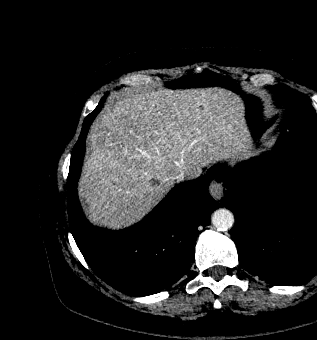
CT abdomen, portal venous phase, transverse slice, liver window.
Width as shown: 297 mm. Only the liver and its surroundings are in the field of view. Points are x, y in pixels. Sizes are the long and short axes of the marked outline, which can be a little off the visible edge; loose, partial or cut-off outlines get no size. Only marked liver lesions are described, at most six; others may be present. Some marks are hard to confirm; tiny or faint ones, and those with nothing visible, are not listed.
This slice shows two marked liver lesions. (1) Oval hypoattenuating, poorly enhancing focal lesion, 10 by 7 mm, in the liver, at (154, 182). (2) Hypoattenuating focal lesion, 4 mm, in the left hepatic lobe, at (201, 107). Lesion 2 is too small to characterize. Lesion 1 is hypoattenuating to the liver parenchyma by about 50 HU (45 versus 95 HU).